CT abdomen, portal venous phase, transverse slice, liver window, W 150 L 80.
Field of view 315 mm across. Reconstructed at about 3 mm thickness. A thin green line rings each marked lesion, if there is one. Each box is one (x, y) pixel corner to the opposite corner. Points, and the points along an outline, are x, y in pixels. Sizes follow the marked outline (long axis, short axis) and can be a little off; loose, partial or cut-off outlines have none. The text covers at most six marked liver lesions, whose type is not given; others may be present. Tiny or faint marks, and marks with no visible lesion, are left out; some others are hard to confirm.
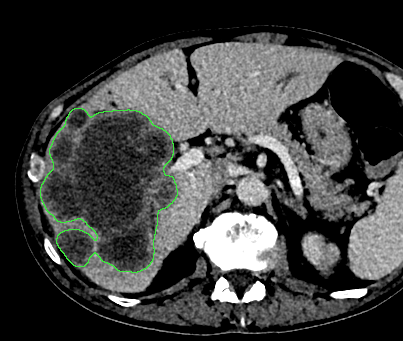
Findings: This slice shows a poorly enhancing, hypoattenuating mass lesion mostly in the right hepatic lobe, about 136 by 110 mm. It measures about 35 HU against about 85 HU in the liver around it.
IMPRESSION: Poorly enhancing, hypoattenuating mass lesion mostly in the right hepatic lobe, up to 13.6 cm here.